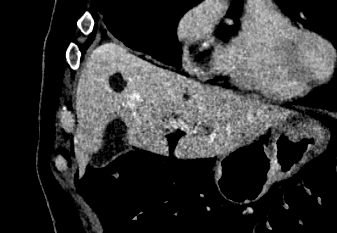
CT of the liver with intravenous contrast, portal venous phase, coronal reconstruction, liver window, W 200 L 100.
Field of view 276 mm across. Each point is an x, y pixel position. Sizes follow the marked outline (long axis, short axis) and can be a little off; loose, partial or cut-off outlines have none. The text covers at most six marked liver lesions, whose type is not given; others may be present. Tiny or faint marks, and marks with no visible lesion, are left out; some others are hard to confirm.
Two marked liver lesions are seen on this plane. (1) Rounded hypoattenuating focal lesion, 16 x 14 mm, in the liver, at (117, 82). (2) Hypoattenuating lesion, in the left hepatic lobe, at (186, 96). This plane passes near its edge. At this size, lesion 2 is too small to characterize. Lesion 1's attenuation is about 10 HU; the adjacent liver is about 125 HU. Its margin is well defined.